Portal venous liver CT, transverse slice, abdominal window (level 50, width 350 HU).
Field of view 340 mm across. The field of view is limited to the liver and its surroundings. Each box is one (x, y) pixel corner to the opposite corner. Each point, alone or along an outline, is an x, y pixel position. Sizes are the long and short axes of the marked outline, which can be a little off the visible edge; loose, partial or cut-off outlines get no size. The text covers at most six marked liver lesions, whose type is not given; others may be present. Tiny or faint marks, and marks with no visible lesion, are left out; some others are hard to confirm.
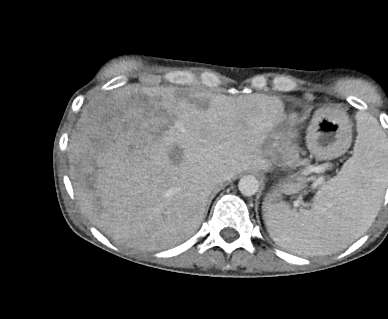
On this image: This slice shows five marked areas, which belong to two liver lesions. (1a) Large hypoattenuating part, mostly in the right hepatic lobe, at (143, 118). (2) 20 by 15 mm poorly enhancing, hypoattenuating lesion mostly in the right hepatic lobe, within (167, 144) to (184, 165). (1b) Hypoattenuating part, in the right liver lobe, at (97, 203). (1c) Poorly enhancing, hypoattenuating part, in the liver, at (180, 95). (1d) Hypoattenuating part, in the left liver lobe, at (203, 102). Part 1a is hypoattenuating to the liver parenchyma by about 20 HU (65 versus 85 HU). Its outline is notched, as when neighboring lesions touch.
Conclusion: Multiple liver lesions in both lobes. All are hypoattenuating to the liver.